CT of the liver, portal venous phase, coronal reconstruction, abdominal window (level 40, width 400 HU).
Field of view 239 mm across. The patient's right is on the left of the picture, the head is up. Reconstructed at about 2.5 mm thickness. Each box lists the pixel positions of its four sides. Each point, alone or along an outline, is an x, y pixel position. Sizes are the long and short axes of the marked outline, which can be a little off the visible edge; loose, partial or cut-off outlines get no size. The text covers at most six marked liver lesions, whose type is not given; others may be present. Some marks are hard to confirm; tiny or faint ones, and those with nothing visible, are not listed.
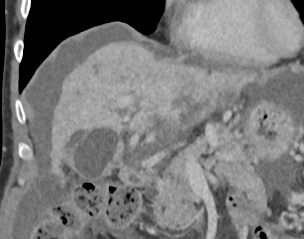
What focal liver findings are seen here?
A hypoattenuating mass lesion is seen in the left lobe.
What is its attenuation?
Its attenuation is about 55 HU; the adjacent liver is about 90 HU. It enhances only in part, measuring from about 25 to 85 HU. It could be a cluster of lesions or two adjacent lesions that have merged.
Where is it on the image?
Position: (189, 106).